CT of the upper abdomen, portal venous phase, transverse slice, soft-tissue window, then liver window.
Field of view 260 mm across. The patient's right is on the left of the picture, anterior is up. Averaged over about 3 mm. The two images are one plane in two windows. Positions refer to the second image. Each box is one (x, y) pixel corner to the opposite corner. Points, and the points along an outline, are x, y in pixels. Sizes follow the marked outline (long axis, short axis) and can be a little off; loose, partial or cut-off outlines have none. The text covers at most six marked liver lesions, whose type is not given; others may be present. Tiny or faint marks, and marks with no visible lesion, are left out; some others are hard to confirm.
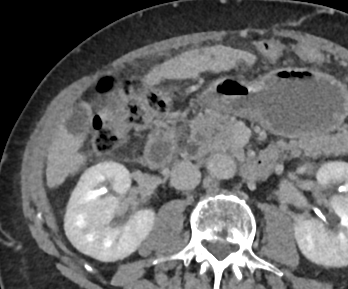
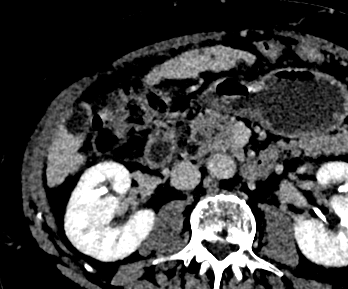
FINDINGS: Two marked liver lesions are seen on this slice. (1) 17 x 14 mm hypoattenuating focal lesion in the right hepatic lobe, outline 75,112 83,113 86,118 84,129 79,133 73,133 67,126 68,119. (2) 9 x 7 mm hypoattenuating focal lesion in the left liver lobe, outline 236,59 244,59 246,64 243,67 238,67 235,65. Lesion 1 measures about 10 HU against about 85 HU in the liver around it.
IMPRESSION: Multiple liver lesions in both lobes, up to 1.7 cm here.